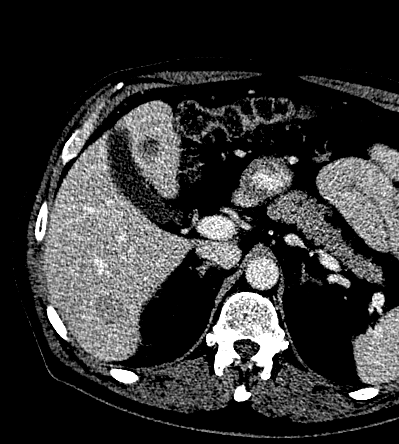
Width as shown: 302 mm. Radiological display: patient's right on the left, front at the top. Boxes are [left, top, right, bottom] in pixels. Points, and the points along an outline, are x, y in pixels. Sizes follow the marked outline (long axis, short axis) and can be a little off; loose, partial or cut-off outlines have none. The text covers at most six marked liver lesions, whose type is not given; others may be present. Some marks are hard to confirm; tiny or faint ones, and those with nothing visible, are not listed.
Abdominal CT with intravenous contrast, portal venous phase, axial slice, liver window, W 160 L 80.
Findings: Two marked liver lesions are seen on this slice. (1) 2.7 x 2.0 cm ovoid faintly hypoattenuating lesion in the right hepatic lobe, outline 106,295 110,295 119,300 127,310 126,317 120,322 109,324 98,316 95,309 96,299 100,296. (2) Rounded hypoattenuating, poorly enhancing focal lesion, 1.9 x 1.8 cm, in the liver, outline 144,137 151,137 156,139 159,143 159,151 150,161 145,161 137,151 137,145 139,141. Lesion 1 measures about 80 HU against about 95 HU in the liver around it.
Impression: Multiple liver lesions, up to 2.7 cm here.